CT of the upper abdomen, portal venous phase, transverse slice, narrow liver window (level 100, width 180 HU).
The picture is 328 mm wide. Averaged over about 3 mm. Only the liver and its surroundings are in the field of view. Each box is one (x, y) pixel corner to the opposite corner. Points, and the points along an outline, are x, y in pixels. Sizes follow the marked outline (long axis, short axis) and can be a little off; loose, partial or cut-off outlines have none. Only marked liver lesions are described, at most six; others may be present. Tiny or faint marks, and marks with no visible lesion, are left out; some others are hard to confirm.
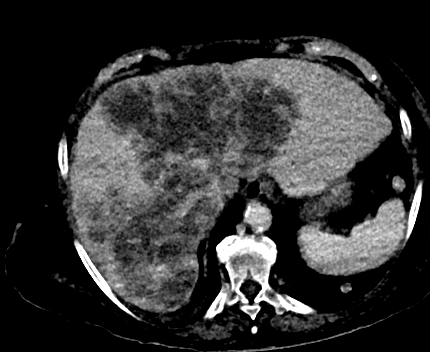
{"findings": "There is a hypoattenuating mass in the liver, measuring about 19.8 x 12.2 cm overall.", "appearance": "Its attenuation is about 60 HU; the adjacent liver is about 105 HU. It is partially enhancing, ranging from about 30 to 95 HU. It could be a cluster of lesions or two adjacent lesions that have merged.", "position": "Its bounding box is (81, 66) to (300, 309).", "impression": "Hypoattenuating mass in the liver, 19.8 cm on this slice."}